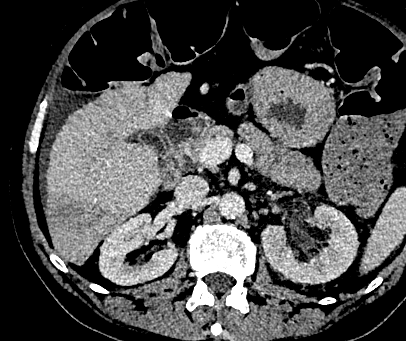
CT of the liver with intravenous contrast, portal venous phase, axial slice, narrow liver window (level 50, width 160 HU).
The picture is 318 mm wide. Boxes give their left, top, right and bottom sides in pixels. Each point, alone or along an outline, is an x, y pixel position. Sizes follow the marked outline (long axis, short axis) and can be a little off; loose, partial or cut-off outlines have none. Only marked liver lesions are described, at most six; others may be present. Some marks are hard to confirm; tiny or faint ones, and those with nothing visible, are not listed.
A mildly hypoattenuating lesion is seen in the right liver lobe. It is hypoattenuating to the liver parenchyma by about 10 HU (55 versus 65 HU). Position: (72, 214).